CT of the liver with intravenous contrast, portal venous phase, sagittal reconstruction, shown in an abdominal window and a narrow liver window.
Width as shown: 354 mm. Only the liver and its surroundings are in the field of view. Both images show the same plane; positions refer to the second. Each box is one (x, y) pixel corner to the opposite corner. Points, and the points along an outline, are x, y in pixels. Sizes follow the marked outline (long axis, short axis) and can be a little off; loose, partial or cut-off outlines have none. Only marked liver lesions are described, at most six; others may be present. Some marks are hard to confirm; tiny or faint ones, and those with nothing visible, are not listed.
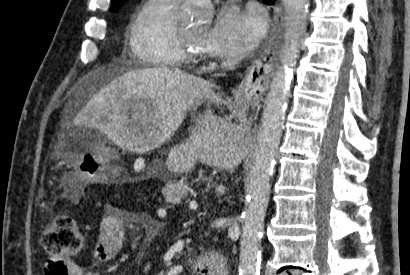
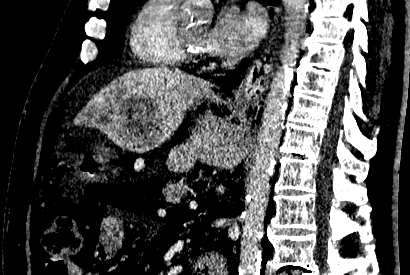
{"findings": "A large hypoattenuating lesion is seen in the left liver lobe.", "appearance": "It measures about 65 HU against about 90 HU in the liver around it.", "position": "(137, 117).", "impression": "Large hypoattenuating lesion in the left liver lobe."}